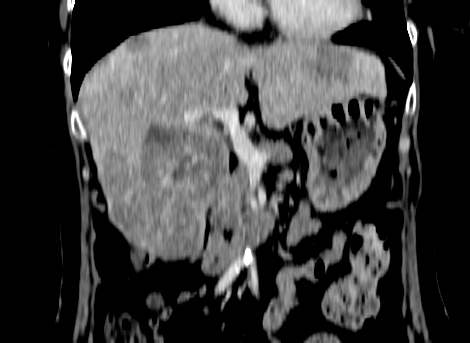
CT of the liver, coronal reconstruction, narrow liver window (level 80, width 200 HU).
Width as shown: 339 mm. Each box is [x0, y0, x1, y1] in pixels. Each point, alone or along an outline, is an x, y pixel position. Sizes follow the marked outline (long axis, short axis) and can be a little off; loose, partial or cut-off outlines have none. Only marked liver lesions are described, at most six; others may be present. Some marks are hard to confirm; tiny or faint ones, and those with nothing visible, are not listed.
This plane shows three marked liver lesions. (1) Lobulated mildly hypoattenuating lesion in the liver, 99 by 89 mm overall, outline 150,125 185,125 190,132 215,135 222,142 225,176 212,197 196,205 203,231 192,239 190,256 154,256 153,249 142,249 141,238 132,238 126,225 112,218 102,156 113,149 122,153 131,170 136,170. (2) Round hypoattenuating mass, 34 by 30 mm, in the left hepatic lobe, outline 320,42 329,42 330,45 334,45 335,49 342,49 343,52 346,52 347,56 350,56 348,79 346,82 321,82 320,79 317,79 316,75 311,75 309,69 306,68 305,62 310,56 314,55. (3) Hypoattenuating focal lesion in the liver, at (136, 43). Only its margin lies in this plane. Lesion 1's attenuation is about 80 HU; the adjacent liver is about 95 HU. It may consist of adjoining lesions.